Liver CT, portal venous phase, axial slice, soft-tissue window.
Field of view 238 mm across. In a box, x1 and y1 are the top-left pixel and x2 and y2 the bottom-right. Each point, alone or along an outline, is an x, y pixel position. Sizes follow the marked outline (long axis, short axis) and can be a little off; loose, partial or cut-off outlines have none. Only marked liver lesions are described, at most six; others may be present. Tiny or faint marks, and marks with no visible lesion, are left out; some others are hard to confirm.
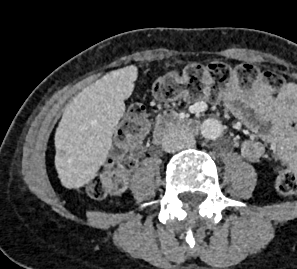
- Findings: Hypoattenuating lesion in the liver, about 0.4 cm. At this size it is too small to characterize.
- Position: Its bounding box is x1=60 y1=150 x2=65 y2=154.
- Impression: Hypoattenuating lesion in the liver, 4 mm on this slice.